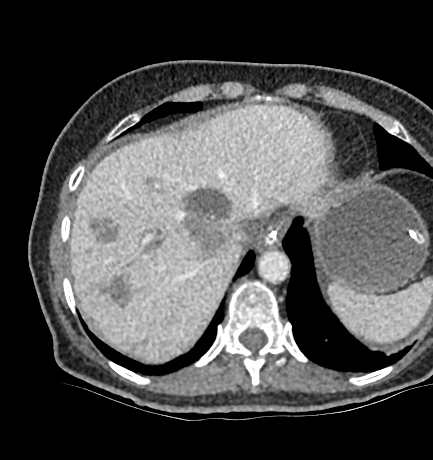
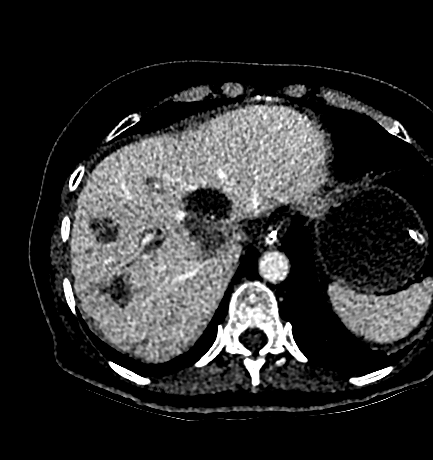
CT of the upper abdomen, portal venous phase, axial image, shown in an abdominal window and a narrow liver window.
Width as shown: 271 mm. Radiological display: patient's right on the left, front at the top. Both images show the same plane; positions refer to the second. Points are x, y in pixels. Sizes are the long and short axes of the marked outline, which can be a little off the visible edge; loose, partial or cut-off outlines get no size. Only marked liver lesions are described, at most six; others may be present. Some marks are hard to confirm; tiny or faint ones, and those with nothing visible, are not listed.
This slice shows four marked liver lesions. (1) Ovoid hypoattenuating lesion, 4.3 x 3.0 cm, in the liver, at (207, 210). (2) Hypoattenuating focal lesion, 2.2 x 2.1 cm, in the right liver lobe, posteriorly, at (119, 290). (3) Poorly enhancing, hypoattenuating lesion, 2.0 x 1.6 cm, in the right liver lobe, at (105, 229). (4) Hypoattenuating lesion, in the liver, at (149, 181). Lesion 1 is hypoattenuating to the liver parenchyma by about 80 HU (45 versus 125 HU). It enhances only in part, measuring from about 5 to 85 HU. Its margin is well defined.